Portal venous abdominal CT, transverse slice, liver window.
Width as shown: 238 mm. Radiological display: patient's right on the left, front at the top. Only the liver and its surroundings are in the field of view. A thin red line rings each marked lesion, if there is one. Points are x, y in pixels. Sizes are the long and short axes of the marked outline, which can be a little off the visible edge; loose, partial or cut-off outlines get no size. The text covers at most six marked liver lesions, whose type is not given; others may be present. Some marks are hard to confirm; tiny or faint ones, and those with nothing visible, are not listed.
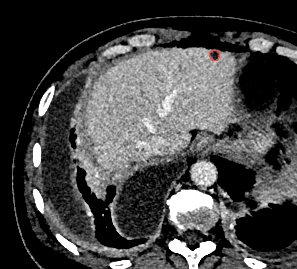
There is a hypoattenuating lesion in the liver, subcapsular, measuring about 0.8 cm. At this size it is too small to characterize.